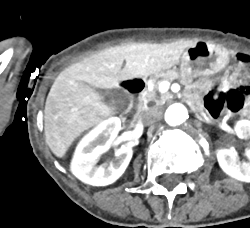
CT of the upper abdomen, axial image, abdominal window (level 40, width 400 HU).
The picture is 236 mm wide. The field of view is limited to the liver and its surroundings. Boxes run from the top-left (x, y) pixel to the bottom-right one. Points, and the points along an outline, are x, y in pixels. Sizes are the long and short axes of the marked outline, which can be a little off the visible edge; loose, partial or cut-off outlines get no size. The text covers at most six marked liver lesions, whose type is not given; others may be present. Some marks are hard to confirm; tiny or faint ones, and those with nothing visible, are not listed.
A hypoattenuating lesion is seen in the right hepatic lobe. It lies at (54, 110).